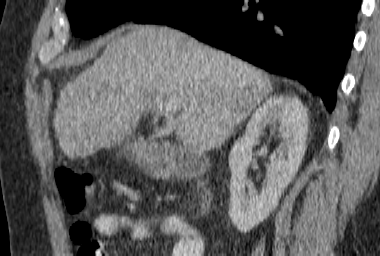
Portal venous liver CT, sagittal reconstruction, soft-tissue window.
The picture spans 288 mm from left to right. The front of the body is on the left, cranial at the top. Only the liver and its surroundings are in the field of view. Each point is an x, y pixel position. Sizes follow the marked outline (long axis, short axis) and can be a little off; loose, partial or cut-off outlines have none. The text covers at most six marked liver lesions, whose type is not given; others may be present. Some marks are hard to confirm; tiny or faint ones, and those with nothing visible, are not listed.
This plane shows a hypoattenuating focal lesion in the liver, abutting the liver capsule, about 8 mm. At this size it is too small to characterize. Position: (184, 40).